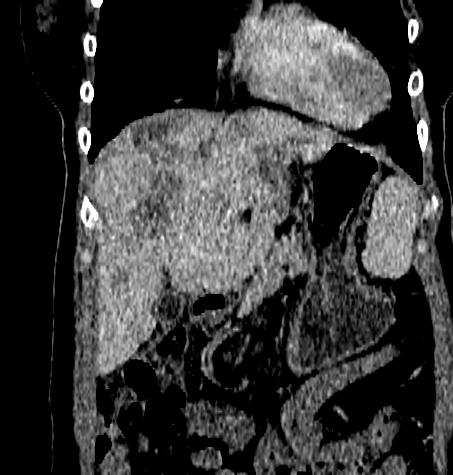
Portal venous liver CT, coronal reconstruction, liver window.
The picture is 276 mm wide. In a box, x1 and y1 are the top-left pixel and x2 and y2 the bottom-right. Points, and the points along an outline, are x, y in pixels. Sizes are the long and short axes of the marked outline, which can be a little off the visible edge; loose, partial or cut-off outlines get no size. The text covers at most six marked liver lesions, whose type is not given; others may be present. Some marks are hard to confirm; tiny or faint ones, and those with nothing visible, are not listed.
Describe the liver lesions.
This plane shows four marked areas, which belong to three liver lesions. (1a) Large hypoattenuating part, in the liver, at (152, 138). (2) Hypoattenuating lesion in the left hepatic lobe, at (267, 164). (3) Hypoattenuating focal lesion in the left liver lobe, at (241, 127). (1b) 7 mm hypoattenuating part in the right hepatic lobe, outline 119,272 123,272 126,281 118,281 117,275.
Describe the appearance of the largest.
Part 1a's attenuation is about 60 HU; the adjacent liver is about 90 HU. It enhances only in part, measuring from about 30 to 90 HU. It could be a cluster of lesions or two adjacent lesions that have merged.